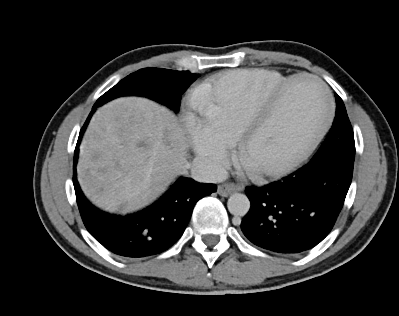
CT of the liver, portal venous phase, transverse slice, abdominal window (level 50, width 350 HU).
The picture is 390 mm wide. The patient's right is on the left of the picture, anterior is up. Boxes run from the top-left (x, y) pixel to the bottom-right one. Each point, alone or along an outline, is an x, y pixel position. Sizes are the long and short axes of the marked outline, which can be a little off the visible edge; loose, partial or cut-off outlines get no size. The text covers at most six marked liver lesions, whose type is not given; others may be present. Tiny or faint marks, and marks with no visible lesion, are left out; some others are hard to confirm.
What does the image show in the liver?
Lesion mainly in the right lobe, about 111 x 83 mm.
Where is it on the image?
Outline: 123,98 136,98 148,103 158,114 163,129 167,127 177,129 182,144 180,148 174,149 166,146 162,142 154,171 149,180 126,200 117,204 106,205 90,199 79,185 77,179 79,147 82,137 92,120 108,105.